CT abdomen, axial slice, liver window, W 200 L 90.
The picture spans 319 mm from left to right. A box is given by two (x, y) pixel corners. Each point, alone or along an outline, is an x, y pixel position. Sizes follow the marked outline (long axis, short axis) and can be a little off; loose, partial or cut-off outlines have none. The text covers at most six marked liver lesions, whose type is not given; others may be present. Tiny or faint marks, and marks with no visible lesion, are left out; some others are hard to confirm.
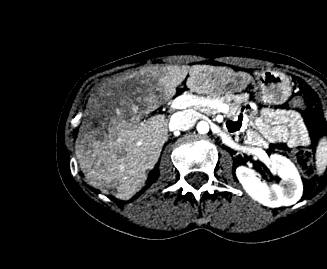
Findings: This slice shows at least three marked areas, which belong to at least two liver lesions. (1a) 103 by 49 mm hypoattenuating part mostly in the right hepatic lobe, outline (144, 74) (158, 79) (165, 90) (165, 99) (147, 111) (137, 113) (134, 117) (134, 122) (122, 130) (115, 141) (95, 141) (93, 143) (94, 149) (92, 154) (86, 155) (80, 146) (81, 135) (79, 130) (97, 88) (109, 81) (118, 82). (2) 11 by 9 mm rounded hypoattenuating lesion in the right hepatic lobe, within (116, 148)-(126, 157). (1b) Hypoattenuating part, in the right lobe, posteriorly, at (114, 184). Part 1a's attenuation is about 65 HU; the adjacent liver is about 105 HU.
Conclusion: Multiple liver lesions in the right lobe, up to 10.3 cm here. All are hypoattenuating to the liver.